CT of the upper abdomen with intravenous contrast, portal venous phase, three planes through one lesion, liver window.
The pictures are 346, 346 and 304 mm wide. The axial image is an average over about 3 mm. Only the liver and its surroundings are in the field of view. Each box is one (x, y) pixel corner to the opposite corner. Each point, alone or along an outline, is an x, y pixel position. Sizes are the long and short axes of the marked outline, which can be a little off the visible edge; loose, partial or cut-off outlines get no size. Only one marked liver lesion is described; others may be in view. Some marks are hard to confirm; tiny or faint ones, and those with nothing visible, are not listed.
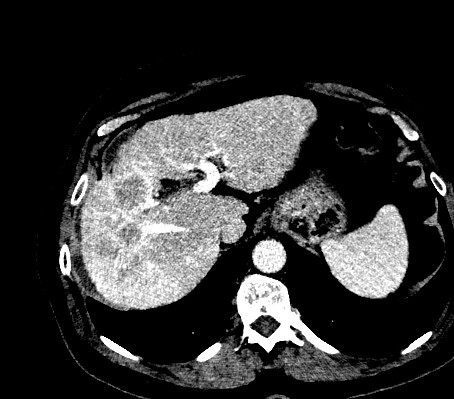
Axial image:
There is a rounded hypoattenuating lesion in the right liver lobe, measuring about 1.6 x 1.5 cm. Its attenuation is about 90 HU; the adjacent liver is about 125 HU. Its bounding box is (120, 224) to (139, 243).
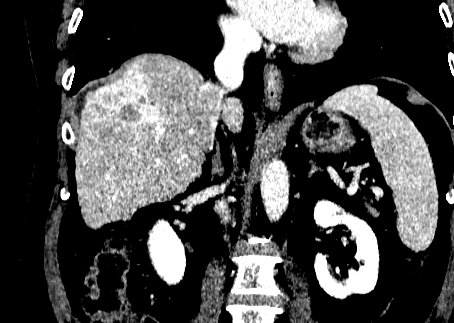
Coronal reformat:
1.5 x 1.3 cm. Its bounding box is (120, 105) to (139, 121).
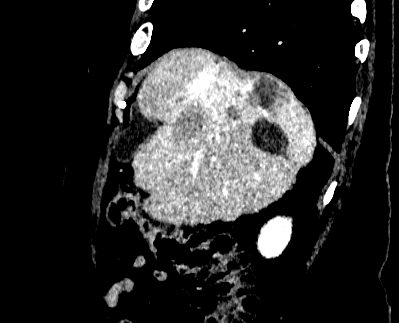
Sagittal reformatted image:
1.3 x 1.0 cm. Location on the image: (226, 105) to (241, 120).
Summary: Rounded hypoattenuating lesion in the right liver lobe.